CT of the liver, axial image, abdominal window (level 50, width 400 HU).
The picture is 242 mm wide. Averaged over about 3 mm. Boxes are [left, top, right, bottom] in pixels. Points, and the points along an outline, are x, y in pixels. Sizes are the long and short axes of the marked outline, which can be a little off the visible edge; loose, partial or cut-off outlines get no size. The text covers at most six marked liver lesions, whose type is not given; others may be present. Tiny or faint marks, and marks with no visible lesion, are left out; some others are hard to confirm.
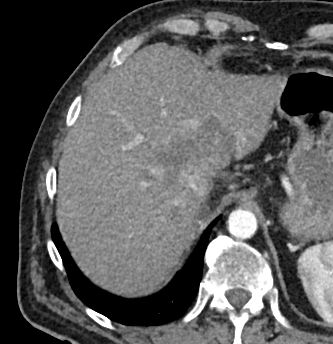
Findings: One marked liver lesion appears as two separate parts on this slice. (1a) Large hypoattenuating part in the liver, at (210, 141). (1b) Rounded hypoattenuating part, 10 by 8 mm, in the right liver lobe, within [170, 207, 180, 219]. Part 1a measures about 50 HU against about 70 HU in the liver around it. It could be a cluster of lesions or two adjacent lesions that have merged.